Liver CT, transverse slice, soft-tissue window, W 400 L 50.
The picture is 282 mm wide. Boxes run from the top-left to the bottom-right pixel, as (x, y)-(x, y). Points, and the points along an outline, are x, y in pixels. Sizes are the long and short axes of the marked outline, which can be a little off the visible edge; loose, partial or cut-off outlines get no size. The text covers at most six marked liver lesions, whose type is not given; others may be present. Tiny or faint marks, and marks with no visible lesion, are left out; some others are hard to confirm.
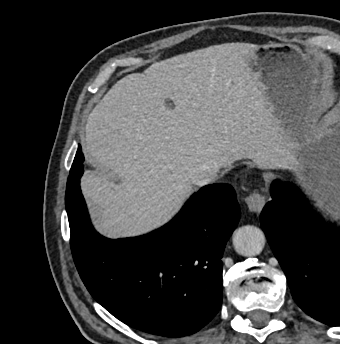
- Findings: A hypoattenuating focal lesion is seen in the liver; it measures about 1.0 x 0.8 cm on this slice.
- Appearance: It is hypoattenuating to the liver parenchyma by about 80 HU (10 versus 90 HU). It is well defined.
- Position: (167, 98) (173, 101) (174, 103) (173, 108) (168, 108) (164, 105) (164, 100).
- Impression: Hypoattenuating focal lesion, 1.0 cm, in the liver.